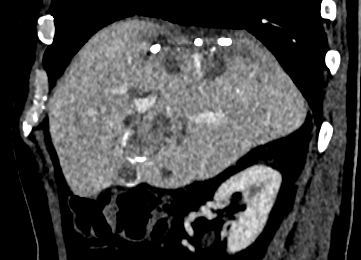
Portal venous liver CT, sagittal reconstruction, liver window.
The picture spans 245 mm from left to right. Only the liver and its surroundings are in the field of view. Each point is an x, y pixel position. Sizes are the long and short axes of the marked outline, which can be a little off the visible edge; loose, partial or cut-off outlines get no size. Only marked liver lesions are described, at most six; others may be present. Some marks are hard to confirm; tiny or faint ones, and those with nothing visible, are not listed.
- Findings: There are three marked areas on this plane; they are parts of two liver lesions. (1) Large heterogeneous lesion mostly in the right hepatic lobe, abutting the liver capsule, at (178, 47). (2a) Hypoattenuating part, in the right lobe, at (148, 139). (2b) 1.0 x 0.9 cm hypoattenuating, poorly enhancing part in the right liver lobe, at (166, 173).
- Appearance: Lesion 1's attenuation is heterogeneous, from about 35 to 140 HU. It could be a cluster of lesions or two adjacent lesions that have merged. A markedly hyperattenuating focus of over 1000 HU lies within it.
- Impression: Multiple liver lesions in the right lobe.